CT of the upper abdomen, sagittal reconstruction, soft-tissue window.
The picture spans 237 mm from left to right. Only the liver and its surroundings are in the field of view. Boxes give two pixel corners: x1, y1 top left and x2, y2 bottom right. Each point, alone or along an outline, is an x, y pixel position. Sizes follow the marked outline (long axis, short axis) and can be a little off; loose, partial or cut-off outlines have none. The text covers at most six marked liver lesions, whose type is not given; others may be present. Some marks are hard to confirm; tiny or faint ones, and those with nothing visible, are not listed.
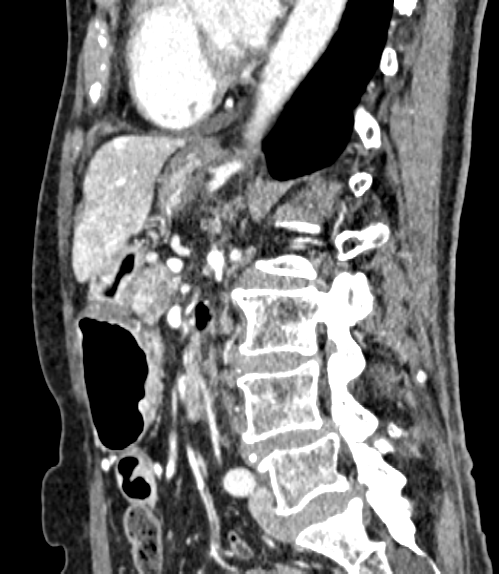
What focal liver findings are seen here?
There is a hyperattenuating lesion in the left lobe, subcapsular.
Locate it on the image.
Position: (120, 142).